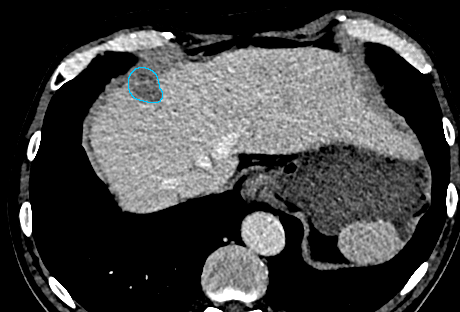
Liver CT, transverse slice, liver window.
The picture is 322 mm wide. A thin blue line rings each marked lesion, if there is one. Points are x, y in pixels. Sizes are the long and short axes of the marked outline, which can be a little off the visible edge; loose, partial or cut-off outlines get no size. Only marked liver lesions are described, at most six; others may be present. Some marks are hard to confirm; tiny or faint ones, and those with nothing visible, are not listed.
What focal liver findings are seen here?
There is an ovoid hypoattenuating lesion in the liver, measuring about 2.7 x 2.1 cm.
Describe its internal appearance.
It measures about 65 HU against about 95 HU in the liver around it.